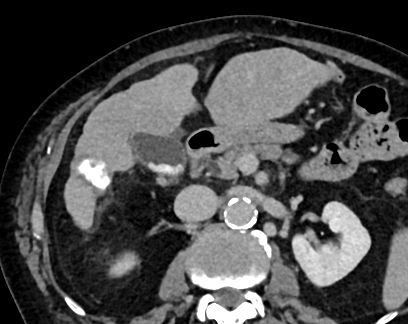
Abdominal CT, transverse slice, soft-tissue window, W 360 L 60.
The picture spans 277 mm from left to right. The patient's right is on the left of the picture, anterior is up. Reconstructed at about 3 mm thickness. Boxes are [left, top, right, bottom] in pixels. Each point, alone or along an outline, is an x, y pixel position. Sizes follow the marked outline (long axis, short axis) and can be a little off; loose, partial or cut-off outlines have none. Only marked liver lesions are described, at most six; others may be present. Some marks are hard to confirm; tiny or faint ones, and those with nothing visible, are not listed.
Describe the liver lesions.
An oval markedly hyperattenuating lesion is seen in the right hepatic lobe, subcapsular; it measures about 28 x 19 mm on this slice.
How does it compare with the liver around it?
It is heterogeneous. It contains markedly hyperattenuating material (over 300 HU) at (93, 174).
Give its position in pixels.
It lies within [73, 157, 108, 190].